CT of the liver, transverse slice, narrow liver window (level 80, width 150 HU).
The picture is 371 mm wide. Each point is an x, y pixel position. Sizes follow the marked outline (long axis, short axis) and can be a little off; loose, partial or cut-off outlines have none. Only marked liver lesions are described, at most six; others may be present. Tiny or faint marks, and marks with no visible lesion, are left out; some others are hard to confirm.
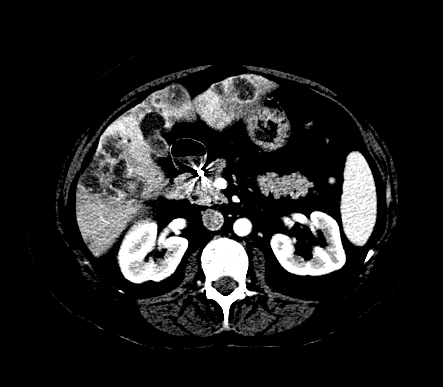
This slice shows four marked areas that join into one lesion outside it. (1a) 6.0 x 4.8 cm hypoattenuating part in the right hepatic lobe, subcapsular, at (108, 176). (1b) Hypoattenuating part in the left hepatic lobe, subcapsular, at (240, 101). (1c) Hypoattenuating part, in the liver, subcapsular, at (152, 123). (1d) Rounded hypoattenuating part, 1.9 x 1.6 cm, in the left hepatic lobe, subcapsular, at (177, 96). Part 1a is hypoattenuating to the liver parenchyma by about 50 HU (55 versus 105 HU). Its attenuation is heterogeneous, from about 20 to 100 HU.